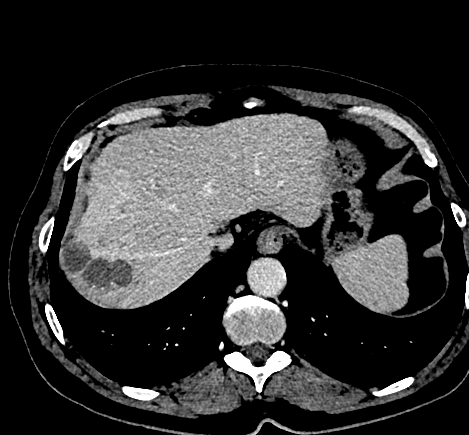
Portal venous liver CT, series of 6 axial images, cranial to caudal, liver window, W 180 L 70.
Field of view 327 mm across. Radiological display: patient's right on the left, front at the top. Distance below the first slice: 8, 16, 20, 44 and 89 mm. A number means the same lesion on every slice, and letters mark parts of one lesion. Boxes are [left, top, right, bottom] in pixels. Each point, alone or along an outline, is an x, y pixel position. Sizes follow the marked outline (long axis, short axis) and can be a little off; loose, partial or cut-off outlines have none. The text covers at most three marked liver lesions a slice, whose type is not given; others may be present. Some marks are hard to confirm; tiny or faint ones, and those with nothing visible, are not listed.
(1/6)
(1) A hypoattenuating, poorly enhancing mass lesion is seen in the right lobe; it measures about 5.3 x 2.3 cm overall on this slice. Its attenuation is about 40 HU; the adjacent liver is about 90 HU. It could be a cluster of lesions or two adjacent lesions that have merged. Location on the image: [62, 242, 132, 289].
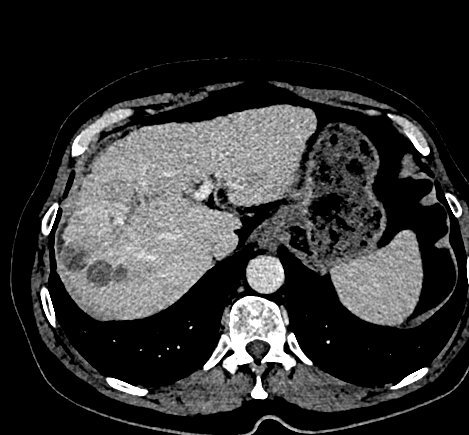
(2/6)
This slice shows at least three marked liver lesions. (1) Poorly enhancing, hypoattenuating mass lesion, 4.9 x 1.9 cm overall, in the right lobe, outline 73,244 79,244 87,248 89,251 90,263 103,260 114,266 123,266 127,271 126,279 111,282 106,285 95,285 87,279 84,269 71,270 66,268 61,260 62,251 65,247. (2) 2.0 x 1.7 cm faintly hypoattenuating lesion in the right hepatic lobe, within [103, 178, 131, 202]. (3) Slightly hypoattenuating focal lesion in the left hepatic lobe, at (253, 179). Lesion 1 is hypoattenuating to the liver parenchyma by about 45 HU (45 versus 90 HU). It could be a cluster of lesions or two adjacent lesions that have merged.
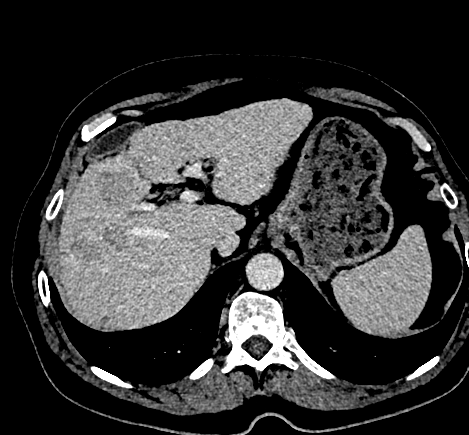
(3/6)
This slice shows three marked liver lesions. (2) Rounded faintly hypoattenuating lesion, 2.8 x 2.6 cm, in the right liver lobe, within [97, 171, 133, 207]. (4) 1.7 x 1.6 cm rounded slightly hypoattenuating lesion in the right liver lobe, within [102, 225, 125, 247]. (1) Mildly hypoattenuating lesion, in the right liver lobe, at (81, 245). It is larger on the slices above. Lesion 2's attenuation is about 80 HU; the adjacent liver is about 90 HU.
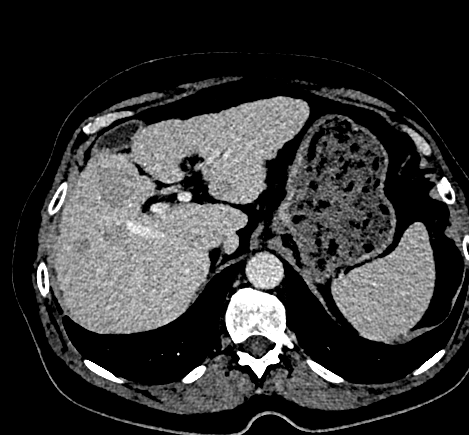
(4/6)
At least three marked liver lesions are seen on this slice. (2) 3.0 x 2.8 cm slightly hypoattenuating lesion in the right liver lobe, within [97, 168, 134, 207]. (4) 1.5 x 1.1 cm oval faintly hypoattenuating focal lesion in the right liver lobe, within [104, 226, 124, 243]. (1) Hypoattenuating lesion in the right hepatic lobe, at (81, 245). It is larger on the slices above. Lesion 2 measures about 80 HU against about 90 HU in the liver around it.
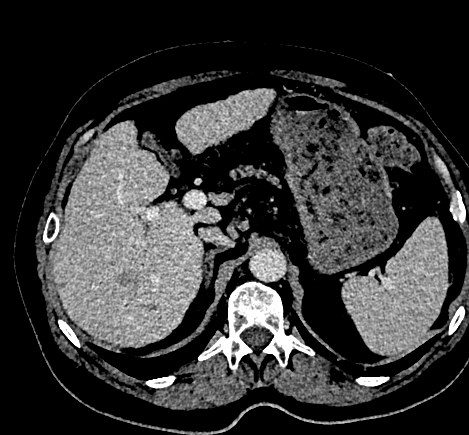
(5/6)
(5) There is a hypoattenuating focal lesion in the right liver lobe, toward the back, measuring about 1.6 x 1.1 cm. It is hypoattenuating to the liver parenchyma by about 20 HU (70 versus 90 HU). Location on the image: [117, 271, 139, 286].
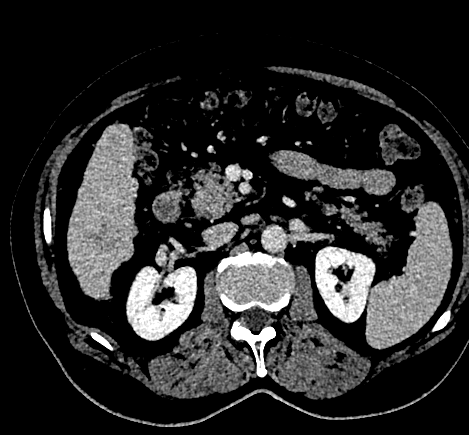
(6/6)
(6) Rounded slightly hypoattenuating lesion in the right liver lobe, about 2.1 x 1.8 cm. Its attenuation is about 75 HU; the adjacent liver is about 90 HU. Position: [90, 224, 119, 249].
IMPRESSION: Six marked liver lesions are seen on these slices in both lobes.